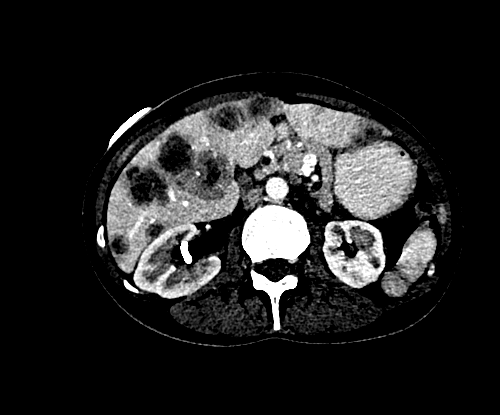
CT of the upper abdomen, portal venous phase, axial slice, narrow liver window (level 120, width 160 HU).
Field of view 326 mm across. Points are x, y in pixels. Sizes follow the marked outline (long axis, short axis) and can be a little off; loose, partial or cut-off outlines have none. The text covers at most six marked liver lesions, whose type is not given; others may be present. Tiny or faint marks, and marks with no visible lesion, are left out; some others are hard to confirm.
This slice shows five marked liver lesions. (1) Lobulated hypoattenuating mass, 70 by 39 mm overall, mostly in the right hepatic lobe, at (206, 174). (2) Lobulated hypoattenuating lesion in the liver, at (230, 118). This slice passes near its lower end. (3) Hypoattenuating lesion, in the left liver lobe, at (373, 132). This slice passes near its lower end. (4) 12 by 10 mm round hypoattenuating, poorly enhancing lesion in the right lobe, at (118, 245). (5) Round hypoattenuating, poorly enhancing lesion, 11 by 9 mm, in the right hepatic lobe, at (155, 230). Lesion 1 measures about 70 HU against about 145 HU in the liver around it. It is partially enhancing. It could be a cluster of lesions or two adjacent lesions that have merged.